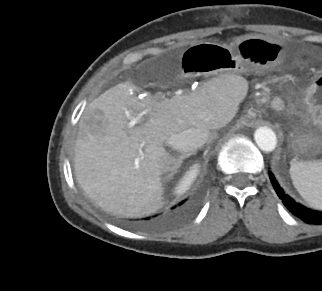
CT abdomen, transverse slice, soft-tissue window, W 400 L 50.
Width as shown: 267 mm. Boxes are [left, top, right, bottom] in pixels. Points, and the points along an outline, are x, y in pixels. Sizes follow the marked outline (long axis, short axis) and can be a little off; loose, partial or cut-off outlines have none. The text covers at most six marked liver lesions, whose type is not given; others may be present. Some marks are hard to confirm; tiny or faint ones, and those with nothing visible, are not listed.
- Findings: There is a rounded hypoattenuating focal lesion in the right hepatic lobe, measuring about 2.3 x 2.0 cm.
- Appearance: It measures about 80 HU against about 105 HU in the liver around it.
- Position: [83, 109, 107, 134].
- Impression: Rounded hypoattenuating focal lesion in the right hepatic lobe, up to 2.3 cm here.